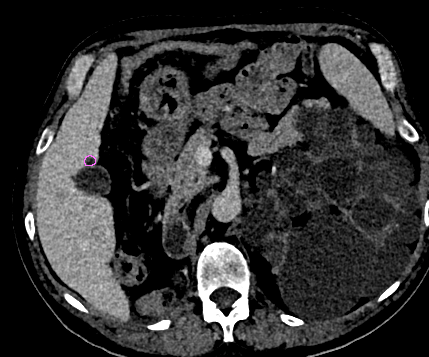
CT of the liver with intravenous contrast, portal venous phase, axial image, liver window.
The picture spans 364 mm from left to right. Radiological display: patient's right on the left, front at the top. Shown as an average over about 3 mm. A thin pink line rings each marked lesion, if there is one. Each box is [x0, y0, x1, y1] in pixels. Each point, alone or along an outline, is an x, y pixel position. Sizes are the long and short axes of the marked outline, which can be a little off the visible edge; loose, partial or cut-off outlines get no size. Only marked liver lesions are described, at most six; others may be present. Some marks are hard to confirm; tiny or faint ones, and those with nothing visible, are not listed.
Findings: This slice shows a hypoattenuating lesion in the right liver lobe, about 9 mm.
IMPRESSION: Hypoattenuating lesion, 9 mm, in the right liver lobe.